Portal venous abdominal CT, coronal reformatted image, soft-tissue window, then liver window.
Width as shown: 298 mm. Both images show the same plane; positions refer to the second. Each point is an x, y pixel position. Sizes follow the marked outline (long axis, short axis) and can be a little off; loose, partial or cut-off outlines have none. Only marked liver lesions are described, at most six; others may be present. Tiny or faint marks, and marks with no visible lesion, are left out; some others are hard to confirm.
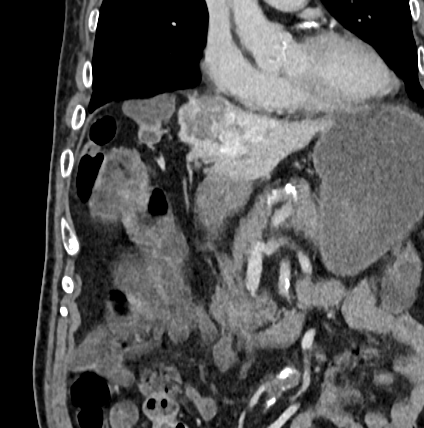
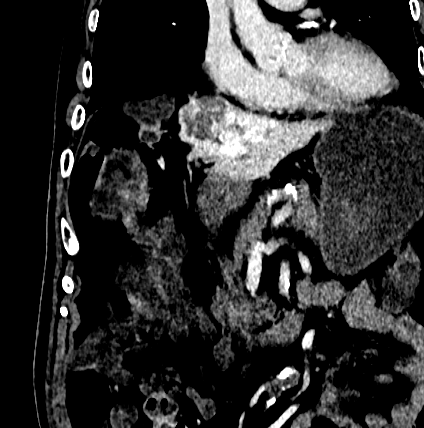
Findings: Lobulated heterogeneous mass lesion in the liver. Its attenuation is heterogeneous, from about 50 to 170 HU. Its outline is notched, as when neighboring lesions touch. Position: (208, 115).
Conclusion: Lobulated heterogeneous mass lesion in the liver on this plane.